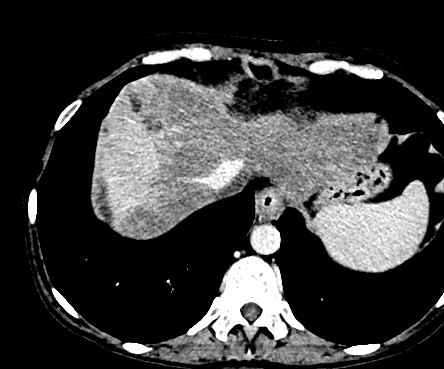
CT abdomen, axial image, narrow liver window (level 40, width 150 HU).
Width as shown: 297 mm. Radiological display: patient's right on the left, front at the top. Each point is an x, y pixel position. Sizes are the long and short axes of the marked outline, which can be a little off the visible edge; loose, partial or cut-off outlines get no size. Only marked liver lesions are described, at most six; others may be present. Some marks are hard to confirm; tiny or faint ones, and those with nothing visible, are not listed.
Two focal liver lesions are marked on this slice. (1) Hypoattenuating lesion in the liver, at (159, 100). (2) Hypoattenuating lesion, in the right liver lobe, at (143, 217). Lesion 1 is hypoattenuating to the liver parenchyma by about 20 HU (45 versus 65 HU).